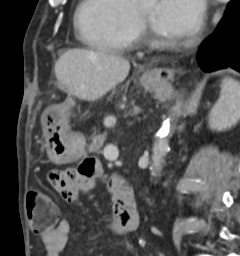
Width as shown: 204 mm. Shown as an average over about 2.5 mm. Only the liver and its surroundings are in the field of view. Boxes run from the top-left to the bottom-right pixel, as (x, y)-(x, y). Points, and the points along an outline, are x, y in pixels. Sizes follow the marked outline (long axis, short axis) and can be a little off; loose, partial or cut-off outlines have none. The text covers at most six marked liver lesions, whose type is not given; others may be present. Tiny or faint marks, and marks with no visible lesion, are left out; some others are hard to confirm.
CT of the liver with intravenous contrast, portal venous phase, sagittal reformat, abdominal window (level 40, width 400 HU).
- Findings: There is a hyperattenuating focal lesion in the liver, measuring about 10 by 7 mm.
- Appearance: It is hyperattenuating to the liver parenchyma by about 40 HU (135 versus 95 HU).
- Position: Its bounding box is (88, 52)-(97, 60).
- Impression: Hyperattenuating focal lesion in the liver, 1.0 cm on this plane.